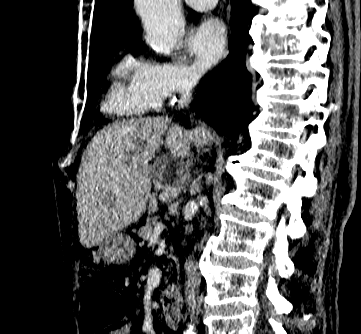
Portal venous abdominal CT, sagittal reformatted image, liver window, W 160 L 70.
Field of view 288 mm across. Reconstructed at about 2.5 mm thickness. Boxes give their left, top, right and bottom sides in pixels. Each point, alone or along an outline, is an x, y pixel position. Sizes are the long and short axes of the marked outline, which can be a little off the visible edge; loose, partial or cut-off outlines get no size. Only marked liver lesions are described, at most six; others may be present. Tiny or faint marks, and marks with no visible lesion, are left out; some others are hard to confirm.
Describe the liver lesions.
A poorly enhancing, hypoattenuating focal lesion is seen mainly in the left lobe.
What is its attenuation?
It measures about 35 HU against about 75 HU in the liver around it.
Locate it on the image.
Position: (163, 172).